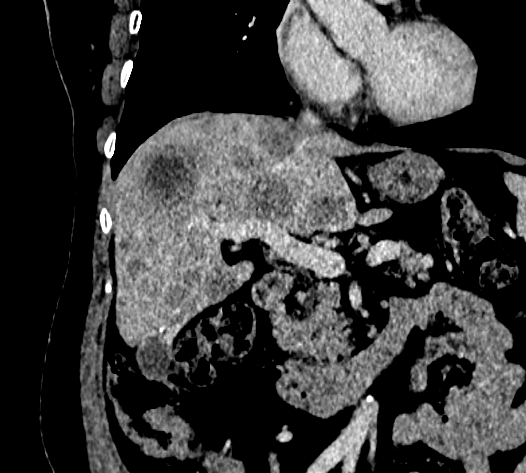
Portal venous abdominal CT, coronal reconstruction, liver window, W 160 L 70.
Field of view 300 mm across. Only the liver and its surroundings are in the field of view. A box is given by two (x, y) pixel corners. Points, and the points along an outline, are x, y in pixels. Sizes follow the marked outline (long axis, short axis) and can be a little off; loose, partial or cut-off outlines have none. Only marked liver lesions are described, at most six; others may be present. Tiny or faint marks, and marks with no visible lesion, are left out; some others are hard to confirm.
- Findings: There are at least nine marked areas on this plane; they are parts of at least five liver lesions. (1) Poorly enhancing, hypoattenuating lesion, 43 by 37 mm, in the right lobe, within (137, 144)-(205, 206). (2) Round hypoattenuating focal lesion, 28 by 28 mm, in the liver, within (249, 174)-(295, 220). (3a) Round hypoattenuating part, 28 by 26 mm, in the liver, abutting the liver capsule, within (258, 117)-(305, 160). (4) Ovoid hypoattenuating lesion, 26 by 20 mm, in the liver, within (304, 191)-(347, 223). (5a) Oval hypoattenuating part, 23 by 17 mm, in the right liver lobe, subcapsular, within (198, 268)-(236, 301). (5b) Slightly hypoattenuating part in the right liver lobe, at (177, 296).
- Appearance: Lesion 1's attenuation is about 45 HU; the adjacent liver is about 80 HU.
- Impression: Multiple liver lesions. All are hypoattenuating to the liver.